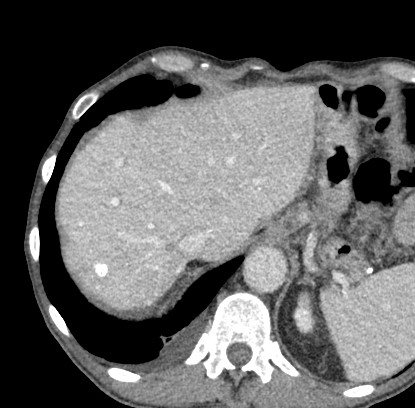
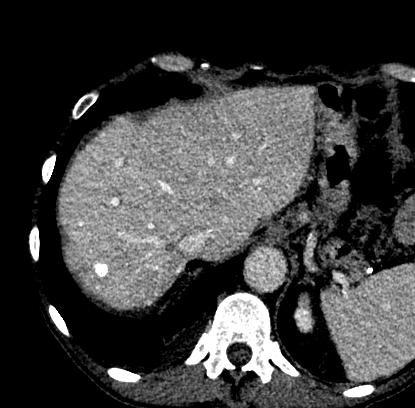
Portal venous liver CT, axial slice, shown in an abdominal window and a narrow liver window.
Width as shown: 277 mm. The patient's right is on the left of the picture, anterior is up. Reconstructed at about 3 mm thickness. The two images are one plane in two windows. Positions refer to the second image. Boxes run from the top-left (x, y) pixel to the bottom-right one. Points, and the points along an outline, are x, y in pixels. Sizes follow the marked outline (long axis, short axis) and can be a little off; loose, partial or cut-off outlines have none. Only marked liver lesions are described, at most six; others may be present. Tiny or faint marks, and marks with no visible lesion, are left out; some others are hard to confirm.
Description: There is a rounded markedly hyperattenuating focal lesion in the right hepatic lobe, toward the back. This slice passes near its lower end. A markedly hyperattenuating focus of over 300 HU lies within it at (99, 268). Location on the image: (101, 268).
Summary: Rounded markedly hyperattenuating focal lesion in the right hepatic lobe.